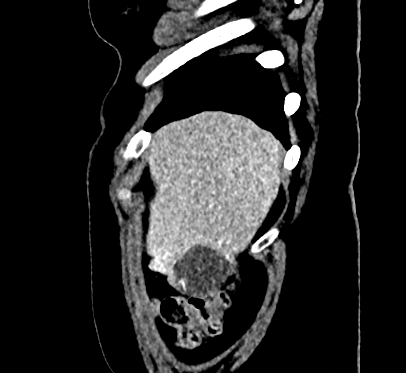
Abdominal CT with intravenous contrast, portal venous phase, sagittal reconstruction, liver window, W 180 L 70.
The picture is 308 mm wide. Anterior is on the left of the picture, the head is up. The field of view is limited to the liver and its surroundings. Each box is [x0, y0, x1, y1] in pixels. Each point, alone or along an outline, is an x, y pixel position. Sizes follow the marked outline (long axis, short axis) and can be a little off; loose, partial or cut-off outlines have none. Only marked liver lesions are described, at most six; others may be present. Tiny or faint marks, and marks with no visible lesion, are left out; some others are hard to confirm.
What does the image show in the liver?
A hypoattenuating, poorly enhancing lesion is seen in the right liver lobe, abutting the liver capsule; it measures about 4.3 x 3.6 cm on this plane.
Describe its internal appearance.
Its attenuation is about 35 HU; the adjacent liver is about 100 HU.
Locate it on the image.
Its edge follows 195,245 203,245 208,249 213,249 214,253 224,253 225,259 223,260 228,261 228,264 225,265 225,273 221,283 213,291 202,296 192,295 191,293 183,291 179,287 176,275 176,261 181,259 182,256 188,253.